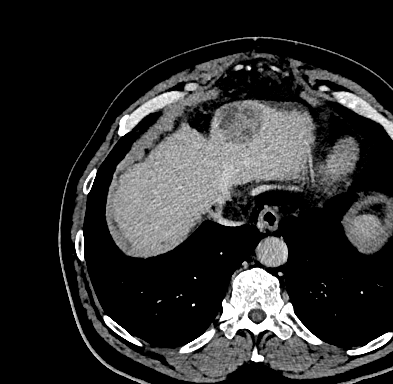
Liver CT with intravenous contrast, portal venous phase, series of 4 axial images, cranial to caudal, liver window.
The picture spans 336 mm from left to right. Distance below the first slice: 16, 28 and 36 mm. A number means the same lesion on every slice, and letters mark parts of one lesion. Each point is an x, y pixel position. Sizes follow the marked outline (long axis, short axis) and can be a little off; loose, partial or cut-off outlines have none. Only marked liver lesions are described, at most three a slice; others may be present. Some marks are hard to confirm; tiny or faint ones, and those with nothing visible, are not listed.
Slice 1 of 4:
(1) This slice shows a rounded hypoattenuating, poorly enhancing mass lesion in the left lobe, about 40 by 37 mm. Its attenuation is about 55 HU; the adjacent liver is about 90 HU.
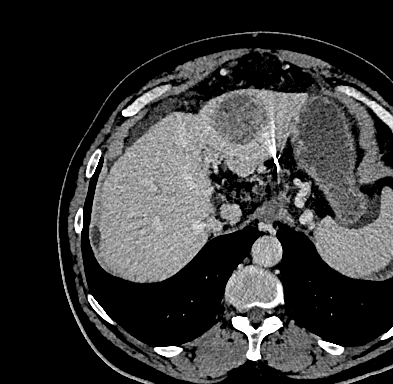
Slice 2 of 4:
(1) This slice shows a rounded poorly enhancing, hypoattenuating mass lesion in the left hepatic lobe, about 50 by 44 mm. It is hypoattenuating to the liver parenchyma by about 40 HU (45 versus 85 HU).
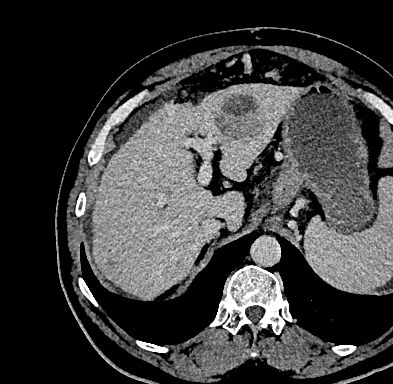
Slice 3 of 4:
(1) There is a round hypoattenuating, poorly enhancing mass lesion in the left liver lobe, measuring about 42 by 39 mm. It is hypoattenuating to the liver parenchyma by about 35 HU (50 versus 85 HU).
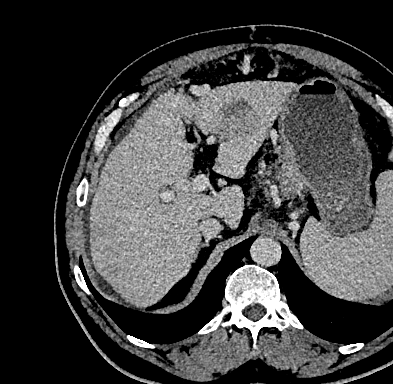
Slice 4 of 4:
(1) There is a round hypoattenuating mass lesion in the left liver lobe, measuring about 33 by 29 mm. It is hypoattenuating to the liver parenchyma by about 20 HU (60 versus 80 HU).
Impression: These slices show one marked liver lesion in the left lobe. It is 5.1 x 4.5 x 5.2 cm in extent (transverse x anteroposterior x craniocaudal), about 56 mL.